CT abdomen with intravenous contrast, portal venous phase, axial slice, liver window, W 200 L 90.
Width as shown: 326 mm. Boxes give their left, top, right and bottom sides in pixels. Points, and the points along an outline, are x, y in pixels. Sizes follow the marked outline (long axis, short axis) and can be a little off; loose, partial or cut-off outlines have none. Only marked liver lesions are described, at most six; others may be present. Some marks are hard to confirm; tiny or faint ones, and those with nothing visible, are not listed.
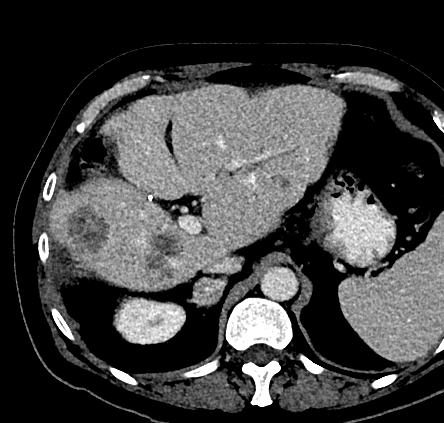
- Findings: This slice shows four marked areas, which belong to three liver lesions. (1a) Large part in the right hepatic lobe, subcapsular, at (113, 298). (1b) 35 by 31 mm hypoattenuating part in the right lobe, within left=67, top=206, right=108, bottom=252. (2) Hypoattenuating lesion, 8 mm, in the left lobe, within left=280, top=178, right=289, bottom=188. (3) Hypoattenuating lesion in the left hepatic lobe, at (252, 91). This slice passes near its upper end. At this size, lesion 2 is too small to characterize.
- Impression: Multiple liver lesions in both lobes.